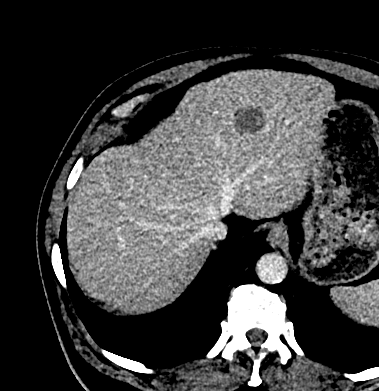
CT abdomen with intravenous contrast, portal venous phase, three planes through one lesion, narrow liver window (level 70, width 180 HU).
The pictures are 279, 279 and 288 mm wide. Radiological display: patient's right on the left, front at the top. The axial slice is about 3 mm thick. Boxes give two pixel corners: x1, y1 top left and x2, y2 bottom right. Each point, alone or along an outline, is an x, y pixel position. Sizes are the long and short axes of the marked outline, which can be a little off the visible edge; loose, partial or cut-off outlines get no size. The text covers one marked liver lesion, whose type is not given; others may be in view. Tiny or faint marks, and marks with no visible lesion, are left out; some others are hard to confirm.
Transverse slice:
Rounded poorly enhancing, hypoattenuating lesion in the left liver lobe, about 2.4 x 2.0 cm. It measures about 40 HU against about 85 HU in the liver around it. Its bounding box is x1=234 y1=107 x2=264 y2=132.
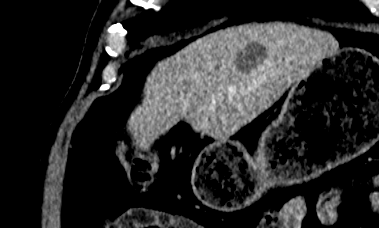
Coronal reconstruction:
2.6 x 1.9 cm. Its bounding box is x1=234 y1=42 x2=266 y2=72.
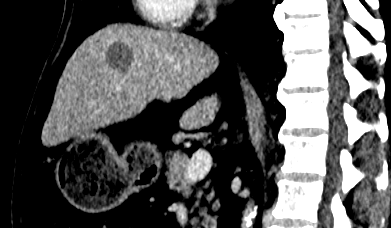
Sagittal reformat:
2.4 x 2.0 cm. Location on the image: x1=106 y1=42 x2=132 y2=72.
Summary: The lesion spans 25 mm transverse, 21 mm anteroposterior and 24 mm craniocaudal, volume about 5.6 mL.